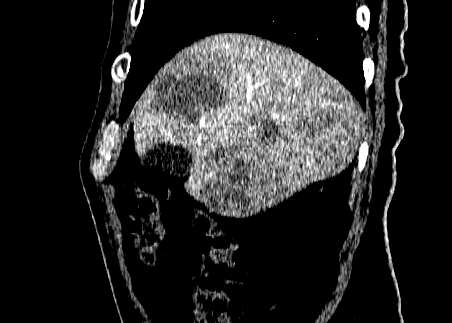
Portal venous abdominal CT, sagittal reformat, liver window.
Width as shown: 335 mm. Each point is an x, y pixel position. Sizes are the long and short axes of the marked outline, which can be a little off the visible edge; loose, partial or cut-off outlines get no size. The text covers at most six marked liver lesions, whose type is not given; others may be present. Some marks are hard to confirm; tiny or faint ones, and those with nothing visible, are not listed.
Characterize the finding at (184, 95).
Poorly enhancing, hypoattenuating lesion in the right lobe. It measures about 50 HU against about 90 HU in the liver around it.
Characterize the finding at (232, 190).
Large hypoattenuating mass in the right lobe. It is hypoattenuating to the liver parenchyma by about 30 HU (55 versus 85 HU). It may consist of adjoining lesions.